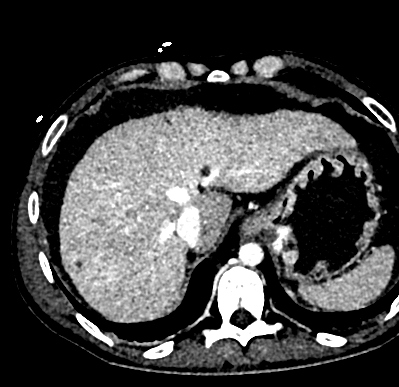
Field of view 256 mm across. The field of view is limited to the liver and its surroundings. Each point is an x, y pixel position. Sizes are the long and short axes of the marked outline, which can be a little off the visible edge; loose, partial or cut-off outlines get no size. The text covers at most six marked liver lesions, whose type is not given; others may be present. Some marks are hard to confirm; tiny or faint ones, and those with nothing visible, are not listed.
Portal venous abdominal CT, transverse slice, narrow liver window (level 100, width 150 HU).
This slice shows at least two marked liver lesions. (1) 7 mm hypoattenuating lesion in the liver, at (205, 171). (2) 6 mm hypoattenuating lesion in the right liver lobe, posteriorly, at (79, 264). Both are too small to characterize.